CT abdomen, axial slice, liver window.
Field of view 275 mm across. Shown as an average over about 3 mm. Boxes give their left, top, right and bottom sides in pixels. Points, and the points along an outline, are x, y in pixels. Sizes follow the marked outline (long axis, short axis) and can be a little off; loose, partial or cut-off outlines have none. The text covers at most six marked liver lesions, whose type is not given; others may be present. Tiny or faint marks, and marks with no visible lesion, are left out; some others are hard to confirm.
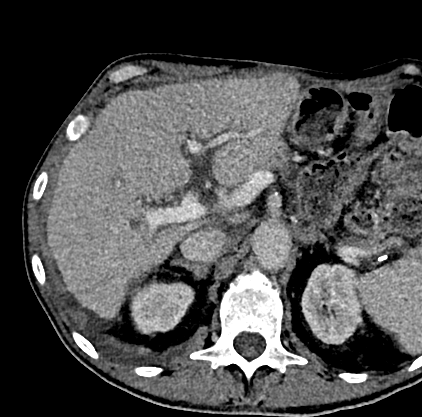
{"findings": "A hypoattenuating focal lesion is seen in the right lobe; it measures about 6 mm on this slice. At this size it is too small to characterize.", "position": "It lies within left=130, top=220, right=139, bottom=228.", "impression": "Hypoattenuating focal lesion in the right lobe, up to 6 mm here."}